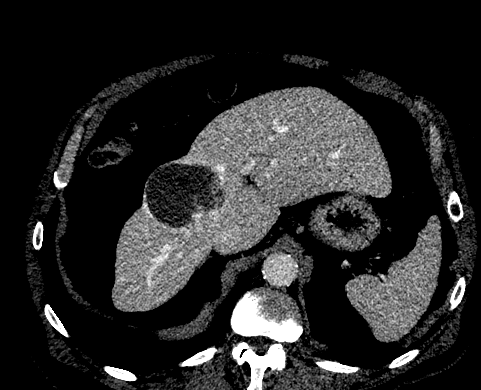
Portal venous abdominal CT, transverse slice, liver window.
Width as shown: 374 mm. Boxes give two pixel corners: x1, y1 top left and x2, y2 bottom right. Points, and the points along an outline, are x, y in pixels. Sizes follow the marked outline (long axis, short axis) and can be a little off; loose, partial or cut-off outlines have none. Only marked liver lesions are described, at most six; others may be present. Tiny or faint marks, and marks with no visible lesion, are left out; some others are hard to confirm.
{"findings": "Hypoattenuating, poorly enhancing mass lesion in the liver, abutting the liver capsule, about 61 by 49 mm.", "appearance": "It is hypoattenuating to the liver parenchyma by about 85 HU (45 versus 130 HU). Its margin is well defined.", "position": "Its outline runs through 170,164 199,165 210,169 214,173 218,185 223,192 221,204 216,205 205,211 201,210 196,212 192,216 191,220 182,226 172,226 157,219 147,204 146,187 149,178 156,170.", "impression": "Hypoattenuating, poorly enhancing mass lesion in the liver, up to 6.1 cm here."}